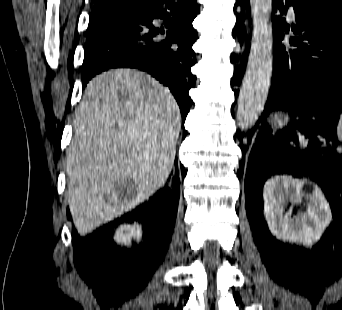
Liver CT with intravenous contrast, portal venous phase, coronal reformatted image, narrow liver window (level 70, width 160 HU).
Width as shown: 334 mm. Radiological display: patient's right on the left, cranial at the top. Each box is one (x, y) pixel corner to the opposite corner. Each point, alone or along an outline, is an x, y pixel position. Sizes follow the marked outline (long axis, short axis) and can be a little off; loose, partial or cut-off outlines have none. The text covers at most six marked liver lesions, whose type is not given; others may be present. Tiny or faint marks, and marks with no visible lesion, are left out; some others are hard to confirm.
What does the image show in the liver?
This plane shows four marked liver lesions. (1) Lobulated hypoattenuating lesion in the right liver lobe, 37 by 27 mm overall, within (103, 175) to (137, 205). (2) Hypoattenuating focal lesion, 15 by 12 mm, in the right liver lobe, within (117, 89) to (131, 100). (3) Mildly hypoattenuating lesion, 15 by 10 mm, in the right liver lobe, within (141, 77) to (151, 91). (4) Mildly hypoattenuating lesion in the right lobe, at (129, 118).
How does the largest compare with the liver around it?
Lesion 1's attenuation is about 60 HU; the adjacent liver is about 85 HU. It could be a cluster of lesions or two adjacent lesions that have merged.